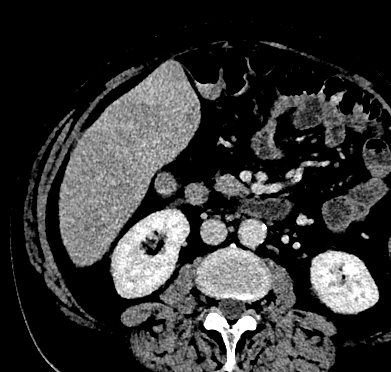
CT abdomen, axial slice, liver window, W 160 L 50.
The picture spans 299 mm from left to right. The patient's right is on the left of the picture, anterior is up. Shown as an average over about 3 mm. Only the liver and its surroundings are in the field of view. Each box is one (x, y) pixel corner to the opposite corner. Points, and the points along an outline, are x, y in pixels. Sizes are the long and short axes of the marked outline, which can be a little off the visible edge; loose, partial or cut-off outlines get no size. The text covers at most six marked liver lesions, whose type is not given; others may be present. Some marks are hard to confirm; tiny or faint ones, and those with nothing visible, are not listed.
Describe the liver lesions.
Faintly hypoattenuating lesion in the liver.
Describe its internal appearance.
It is hypoattenuating to the liver parenchyma by about 10 HU (55 versus 65 HU).
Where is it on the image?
Position: (143, 115).